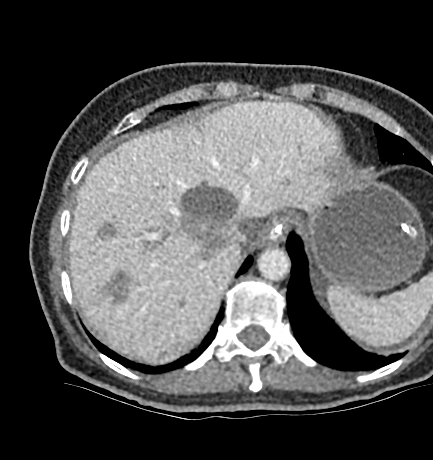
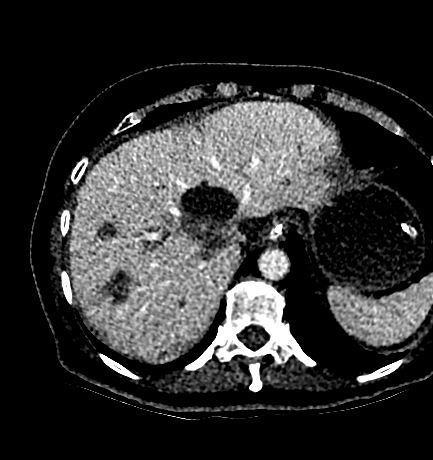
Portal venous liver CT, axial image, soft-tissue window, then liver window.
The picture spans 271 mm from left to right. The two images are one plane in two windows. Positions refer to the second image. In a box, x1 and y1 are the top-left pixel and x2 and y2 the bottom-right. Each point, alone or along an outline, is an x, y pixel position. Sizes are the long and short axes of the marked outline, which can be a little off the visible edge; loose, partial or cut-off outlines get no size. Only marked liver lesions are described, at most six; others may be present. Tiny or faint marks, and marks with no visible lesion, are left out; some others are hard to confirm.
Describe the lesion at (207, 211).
Hypoattenuating mass in the liver, about 48 x 35 mm. Its attenuation is about 40 HU; the adjacent liver is about 130 HU. It enhances only in part, measuring from about 5 to 85 HU. It is well defined.
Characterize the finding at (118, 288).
Hypoattenuating, poorly enhancing lesion in the right hepatic lobe, about 22 x 19 mm. It is hypoattenuating to the liver parenchyma by about 70 HU (55 versus 125 HU). It is well circumscribed.
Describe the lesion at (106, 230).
Hypoattenuating, poorly enhancing lesion in the right hepatic lobe, about 14 x 12 mm. Its attenuation is about 55 HU; the adjacent liver is about 125 HU. It is well circumscribed.